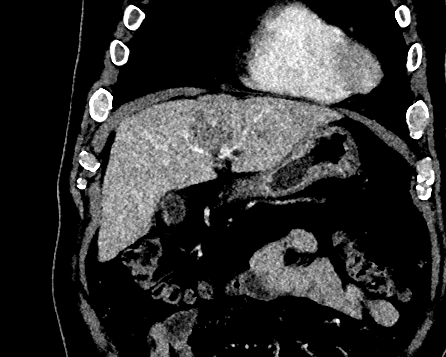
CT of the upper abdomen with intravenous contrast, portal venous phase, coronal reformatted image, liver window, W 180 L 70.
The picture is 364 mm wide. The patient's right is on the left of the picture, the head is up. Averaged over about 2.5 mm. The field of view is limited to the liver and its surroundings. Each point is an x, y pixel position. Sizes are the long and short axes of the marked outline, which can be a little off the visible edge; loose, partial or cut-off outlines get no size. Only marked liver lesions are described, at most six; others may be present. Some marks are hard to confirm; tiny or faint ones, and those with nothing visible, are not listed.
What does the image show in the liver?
This plane shows a mildly hypoattenuating lesion in the left liver lobe.
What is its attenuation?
It measures about 70 HU against about 85 HU in the liver around it.
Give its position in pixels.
Location on the image: (216, 129).